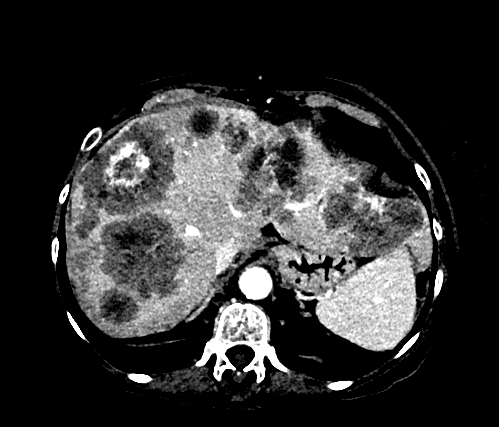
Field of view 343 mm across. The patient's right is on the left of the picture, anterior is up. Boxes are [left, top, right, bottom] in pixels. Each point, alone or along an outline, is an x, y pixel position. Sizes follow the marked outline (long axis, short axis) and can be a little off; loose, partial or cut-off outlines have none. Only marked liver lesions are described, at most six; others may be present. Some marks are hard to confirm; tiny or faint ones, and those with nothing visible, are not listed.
CT of the liver, axial slice, liver window.
On this image: This slice shows four marked areas that join into one lesion outside it. (1a) Hypoattenuating part mostly in the right hepatic lobe, 13.6 x 6.5 cm overall, within [76, 123, 193, 317]. (1b) Large hypoattenuating part, in the left lobe, at (274, 180). (1c) Large hypoattenuating part in the left hepatic lobe, at (369, 210). (1d) 2.4 x 2.0 cm round hypoattenuating part in the left liver lobe, outline 197,109 211,110 218,115 219,127 208,136 196,136 186,126 186,122 190,115. Part 1a measures about 85 HU against about 130 HU in the liver around it. Its attenuation is heterogeneous, from about 50 to 145 HU. It could be a cluster of lesions or two adjacent lesions that have merged.